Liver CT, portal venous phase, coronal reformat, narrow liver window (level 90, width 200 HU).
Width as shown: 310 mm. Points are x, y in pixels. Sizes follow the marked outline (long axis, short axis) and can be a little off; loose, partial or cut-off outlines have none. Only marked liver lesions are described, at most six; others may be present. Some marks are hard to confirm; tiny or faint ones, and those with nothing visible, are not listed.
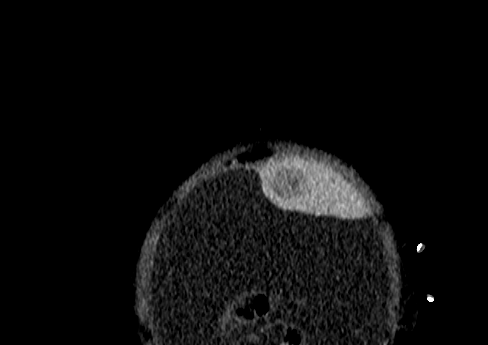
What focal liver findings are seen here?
There is a round hypoattenuating lesion in the left liver lobe, measuring about 25 x 22 mm.
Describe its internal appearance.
It measures about 80 HU against about 100 HU in the liver around it.